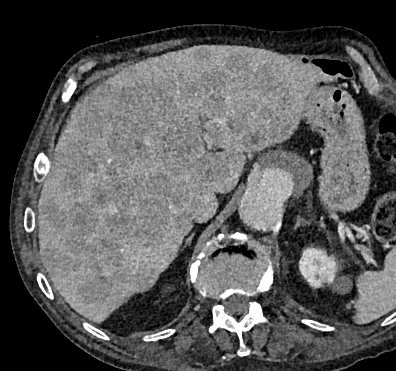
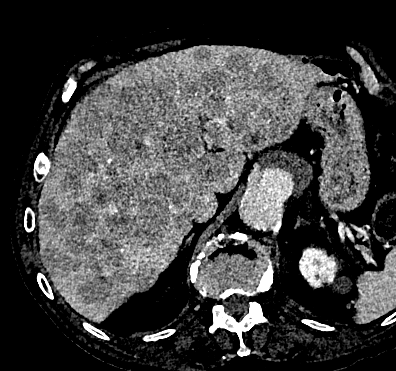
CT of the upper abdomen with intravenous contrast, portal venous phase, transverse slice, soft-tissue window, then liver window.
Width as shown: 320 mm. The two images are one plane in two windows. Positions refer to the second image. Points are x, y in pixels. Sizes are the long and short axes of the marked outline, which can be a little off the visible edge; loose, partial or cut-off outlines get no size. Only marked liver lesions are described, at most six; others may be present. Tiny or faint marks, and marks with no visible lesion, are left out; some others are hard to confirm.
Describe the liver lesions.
This slice shows at least seven marked areas that join into one lesion outside it. (1a) Large hypoattenuating part, in the right liver lobe, at (154, 203). (1b) Large hypoattenuating part in the liver, at (126, 115). (1c) Lobulated mildly hypoattenuating part in the left lobe, at (274, 129). (1d) Faintly hypoattenuating part in the left hepatic lobe, at (251, 73). (1e) Hypoattenuating part in the left hepatic lobe, at (207, 87). (1f) 1.6 x 1.1 cm ovoid hypoattenuating part in the left hepatic lobe, at (200, 54).
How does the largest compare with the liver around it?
Part 1a is hypoattenuating to the liver parenchyma by about 25 HU (70 versus 95 HU). It may consist of adjoining lesions.